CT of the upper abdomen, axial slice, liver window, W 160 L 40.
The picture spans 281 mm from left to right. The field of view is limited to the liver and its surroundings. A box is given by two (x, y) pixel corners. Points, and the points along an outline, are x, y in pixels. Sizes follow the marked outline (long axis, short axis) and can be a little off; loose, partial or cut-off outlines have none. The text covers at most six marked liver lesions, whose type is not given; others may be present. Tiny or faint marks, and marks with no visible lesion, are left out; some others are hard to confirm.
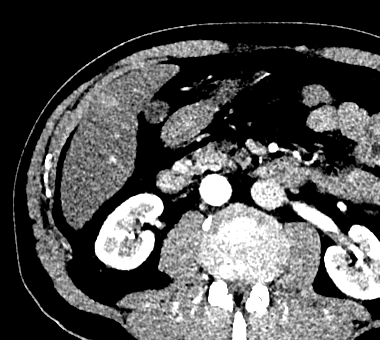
This slice shows a lesion in the right liver lobe. It lies at (103, 101).